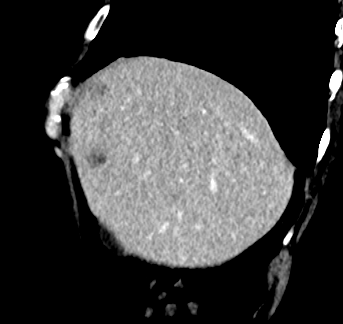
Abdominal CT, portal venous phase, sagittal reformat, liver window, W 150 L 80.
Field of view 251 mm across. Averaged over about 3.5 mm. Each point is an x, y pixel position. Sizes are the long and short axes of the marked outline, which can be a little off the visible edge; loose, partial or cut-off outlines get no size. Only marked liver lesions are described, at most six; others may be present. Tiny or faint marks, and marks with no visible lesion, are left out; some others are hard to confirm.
Description: Two focal liver lesions are marked on this plane. (1) 1.6 x 1.5 cm hypoattenuating lesion in the right lobe, toward the front, at (95, 158). (2) Mildly hypoattenuating lesion, in the right lobe, anteriorly, at (96, 90). Lesion 1's attenuation is about 75 HU; the adjacent liver is about 100 HU.
Conclusion: Two liver lesions in the right lobe on this plane.